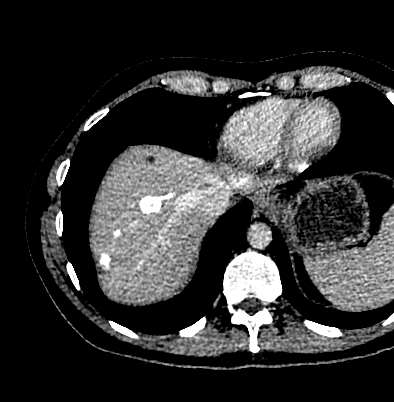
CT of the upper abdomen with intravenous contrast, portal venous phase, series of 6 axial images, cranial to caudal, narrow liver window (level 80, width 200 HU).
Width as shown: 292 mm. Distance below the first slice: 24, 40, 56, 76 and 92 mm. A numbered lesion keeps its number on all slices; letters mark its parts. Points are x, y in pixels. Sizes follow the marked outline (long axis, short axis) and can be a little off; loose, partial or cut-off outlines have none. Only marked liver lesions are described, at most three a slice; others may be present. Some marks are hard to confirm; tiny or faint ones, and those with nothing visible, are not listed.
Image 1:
Three focal liver lesions are marked on this slice. (1) Rounded markedly hyperattenuating lesion, 16 x 14 mm, in the right lobe, at (149, 204). (2) 9 mm markedly hyperattenuating lesion in the right lobe, posteriorly, at (104, 260). (3) Hypoattenuating lesion, 6 mm, in the right lobe, at (150, 159). Lesion 3 is too small to characterize. Lesion 1 contains markedly hyperattenuating material (over 500 HU).
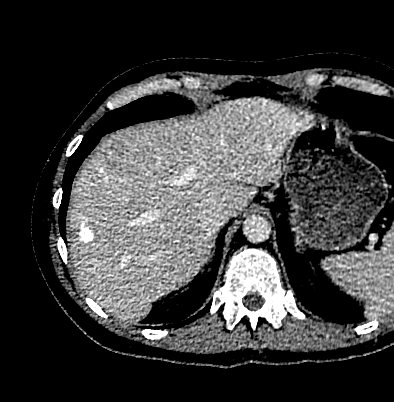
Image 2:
(4) A markedly hyperattenuating lesion is seen in the right liver lobe; it measures about 11 x 10 mm on this slice. It contains markedly hyperattenuating material (over 300 HU). Position: (86, 235).
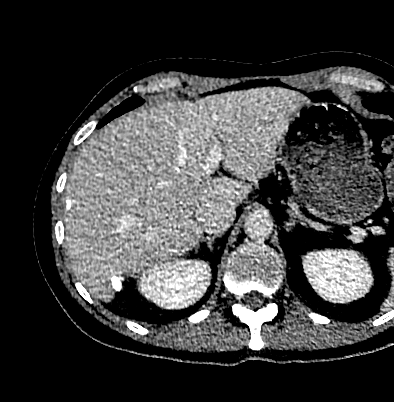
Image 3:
(5) There is a markedly hyperattenuating lesion in the right lobe, posteriorly, subcapsular. It is larger on the slices above. A markedly hyperattenuating focus of over 300 HU lies within it. Position: (117, 284).
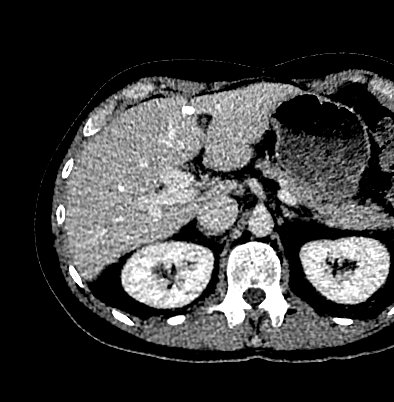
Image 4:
(6) Markedly hyperattenuating focal lesion in the liver, about 5 mm. At this size it is too small to characterize. It contains markedly hyperattenuating material (over 500 HU). It lies at (187, 110).
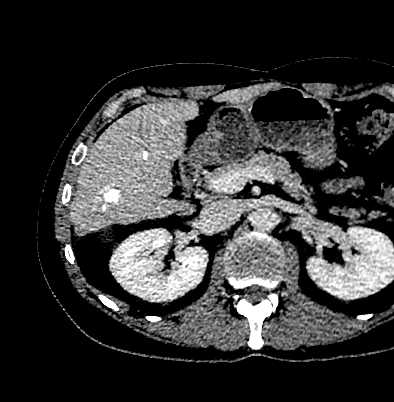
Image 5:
(7) There is a rounded hyperattenuating focal lesion in the right liver lobe, measuring about 10 x 9 mm. It lies at (111, 195).
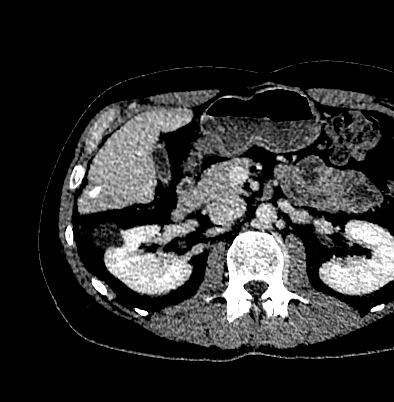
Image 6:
(8) There is a hyperattenuating lesion in the right hepatic lobe. It is larger on the slices above. Position: (95, 191).
Conclusion: These slices show eight marked liver lesions. The largest by volume has a longest axial diameter of 16 mm over all slices, spans 18 mm from top to bottom and holds about 2.2 mL.